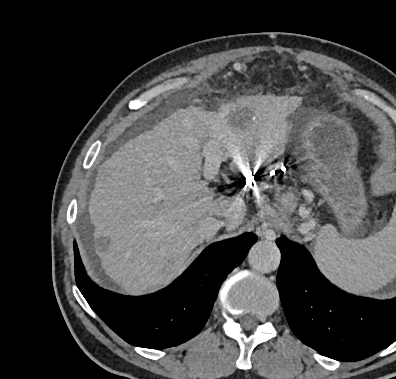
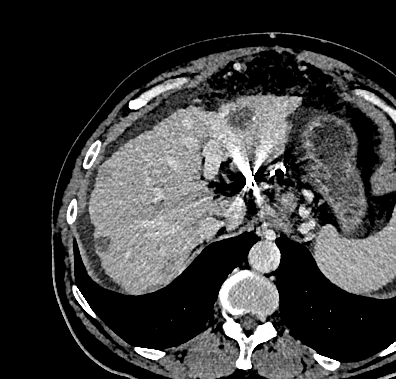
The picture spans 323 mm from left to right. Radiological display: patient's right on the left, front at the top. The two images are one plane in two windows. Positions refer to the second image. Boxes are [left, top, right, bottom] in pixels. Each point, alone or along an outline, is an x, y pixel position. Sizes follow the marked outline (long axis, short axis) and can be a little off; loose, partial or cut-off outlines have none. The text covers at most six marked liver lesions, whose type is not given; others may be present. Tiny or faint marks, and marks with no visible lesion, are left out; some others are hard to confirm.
CT abdomen, transverse slice, soft-tissue window, then liver window.
At least two marked liver lesions are seen on this slice. (1) Hypoattenuating lesion, 2.3 x 2.0 cm, in the liver, outline 243,106 247,106 253,111 251,123 243,131 235,130 229,125 227,117 232,110. (2) Rounded hypoattenuating lesion, 1.4 x 1.3 cm, in the liver, outline 100,236 104,236 110,239 110,246 108,250 105,252 99,251 95,246 95,241. Lesion 1 is hypoattenuating to the liver parenchyma by about 45 HU (40 versus 85 HU).